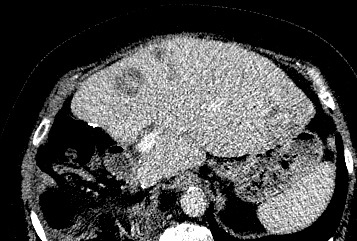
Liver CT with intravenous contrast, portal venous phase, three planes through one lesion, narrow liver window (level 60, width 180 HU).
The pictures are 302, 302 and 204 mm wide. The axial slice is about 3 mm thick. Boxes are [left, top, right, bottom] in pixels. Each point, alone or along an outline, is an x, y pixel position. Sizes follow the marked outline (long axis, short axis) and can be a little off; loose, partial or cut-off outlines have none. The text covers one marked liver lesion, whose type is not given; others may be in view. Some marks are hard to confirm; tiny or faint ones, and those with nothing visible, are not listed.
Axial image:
Rounded hypoattenuating focal lesion in the liver, about 28 x 26 mm. It measures about 60 HU against about 90 HU in the liver around it. Outline: 126,67 133,67 138,69 144,77 144,81 139,91 134,96 120,95 116,92 113,87 114,77 122,69.
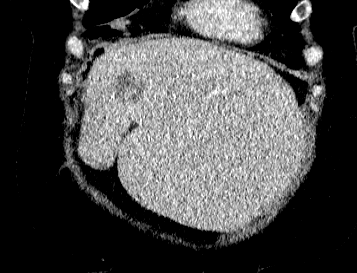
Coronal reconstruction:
29 x 27 mm. Its edge follows 124,71 132,72 144,84 142,96 137,102 134,103 123,102 120,101 115,96 113,91 115,81 119,74.
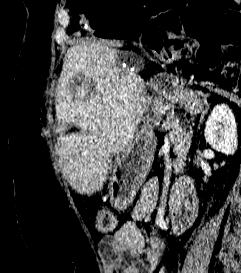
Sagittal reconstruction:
28 x 26 mm. Outline: 79,71 85,72 96,81 96,93 94,96 87,99 86,101 74,102 71,101 69,92 67,89 67,84 69,79 76,72.
IMPRESSION: The lesion is 2.7 x 2.6 x 2.8 cm in extent (transverse x anteroposterior x craniocaudal), about 9.5 mL.